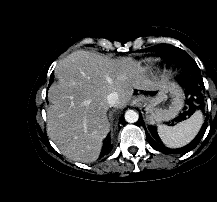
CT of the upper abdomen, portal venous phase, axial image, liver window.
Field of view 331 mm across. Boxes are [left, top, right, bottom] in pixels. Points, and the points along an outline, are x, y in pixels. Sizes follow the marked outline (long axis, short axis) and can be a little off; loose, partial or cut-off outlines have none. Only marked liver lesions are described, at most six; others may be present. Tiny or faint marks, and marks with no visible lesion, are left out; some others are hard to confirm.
{"findings": "Hypoattenuating lesion in the left hepatic lobe.", "appearance": "It measures about 30 HU against about 75 HU in the liver around it.", "position": "(142, 64).", "impression": "Hypoattenuating lesion in the left hepatic lobe."}